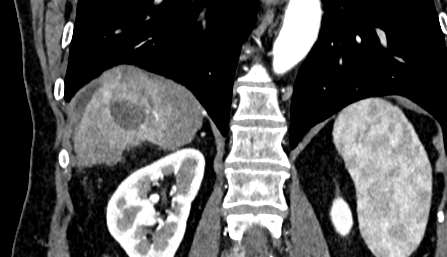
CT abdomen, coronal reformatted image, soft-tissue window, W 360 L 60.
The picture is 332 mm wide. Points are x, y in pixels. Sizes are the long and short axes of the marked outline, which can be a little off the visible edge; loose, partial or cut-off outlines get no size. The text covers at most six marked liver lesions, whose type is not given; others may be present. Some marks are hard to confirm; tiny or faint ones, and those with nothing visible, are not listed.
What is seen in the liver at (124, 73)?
Round hypoattenuating lesion in the right lobe, subcapsular, about 11 by 10 mm. It is hypoattenuating to the liver parenchyma by about 40 HU (45 versus 85 HU).
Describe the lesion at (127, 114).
Hypoattenuating focal lesion in the right hepatic lobe, about 28 by 21 mm. It is hypoattenuating to the liver parenchyma by about 65 HU (30 versus 95 HU). It is well circumscribed.